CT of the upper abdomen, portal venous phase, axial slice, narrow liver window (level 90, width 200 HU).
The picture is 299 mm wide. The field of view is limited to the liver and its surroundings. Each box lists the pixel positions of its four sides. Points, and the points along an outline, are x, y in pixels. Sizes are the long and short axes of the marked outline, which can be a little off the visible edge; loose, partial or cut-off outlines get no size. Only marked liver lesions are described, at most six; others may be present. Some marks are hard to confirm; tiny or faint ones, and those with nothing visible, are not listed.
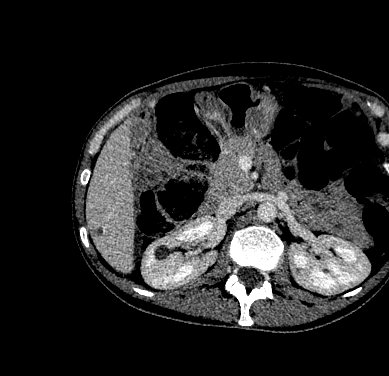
Description: There is a hypoattenuating lesion in the right lobe, measuring about 0.7 cm. At this size it is too small to characterize. Outline: (97, 228) (102, 229) (102, 232) (100, 234) (96, 234) (94, 232) (94, 230).
IMPRESSION: Hypoattenuating lesion, 7 mm, in the right lobe.